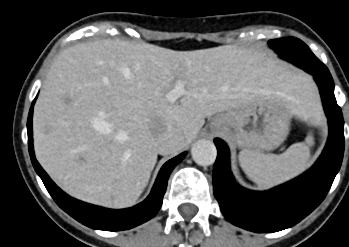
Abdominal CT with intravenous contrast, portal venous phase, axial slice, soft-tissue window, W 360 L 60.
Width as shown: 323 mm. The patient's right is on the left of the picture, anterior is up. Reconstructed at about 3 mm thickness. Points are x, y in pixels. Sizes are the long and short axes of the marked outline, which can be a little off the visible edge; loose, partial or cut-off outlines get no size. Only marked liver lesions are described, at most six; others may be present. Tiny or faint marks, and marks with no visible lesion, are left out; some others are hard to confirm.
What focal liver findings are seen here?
At least five marked liver lesions are seen on this slice. (1) Hypoattenuating lesion, 2.2 x 1.8 cm, in the liver, at (157, 125). (2) 1.0 x 0.9 cm round hypoattenuating lesion in the right liver lobe, at (68, 100). (3) 0.9 cm hypoattenuating lesion in the right hepatic lobe, at (47, 129). (4) 0.8 cm hypoattenuating lesion in the right hepatic lobe, at (81, 159). (5) 0.3 cm hypoattenuating lesion in the right hepatic lobe, posteriorly, at (111, 197). At this size, lesions 4 and 5 are too small to characterize.
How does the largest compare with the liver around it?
Lesion 1 is hypoattenuating to the liver parenchyma by about 25 HU (85 versus 110 HU).